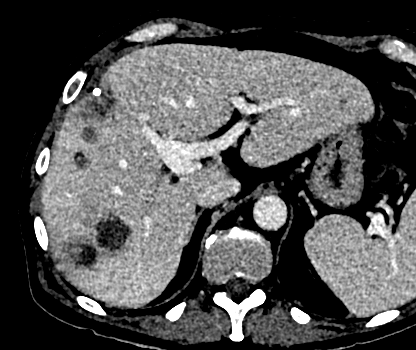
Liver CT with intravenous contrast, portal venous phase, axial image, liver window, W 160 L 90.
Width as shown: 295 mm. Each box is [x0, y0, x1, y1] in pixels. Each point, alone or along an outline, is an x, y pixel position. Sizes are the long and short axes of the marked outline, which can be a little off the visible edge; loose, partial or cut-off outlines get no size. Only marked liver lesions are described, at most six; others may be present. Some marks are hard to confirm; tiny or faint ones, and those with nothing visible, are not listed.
Description: At least five marked liver lesions are seen on this slice. (1) Hypoattenuating mass in the right hepatic lobe, posteriorly, at (112, 233). This slice passes near its lower end. (2) 29 by 18 mm oval hypoattenuating focal lesion in the right hepatic lobe, anteriorly, within [78, 90, 115, 120]. (3) 13 by 11 mm rounded hypoattenuating focal lesion in the right hepatic lobe, within [82, 127, 97, 142]. (4) Poorly enhancing, hypoattenuating lesion in the right liver lobe, at (81, 161). This slice passes near its upper end. (5) Hypoattenuating focal lesion, in the left liver lobe, at (342, 102). This slice passes near its upper end. Lesion 1 measures about 40 HU against about 105 HU in the liver around it. It enhances only in part, measuring from about 15 to 85 HU. Its outline is notched, as when neighboring lesions touch.
Impression: Multiple liver lesions in both lobes. All are hypoattenuating to the liver.